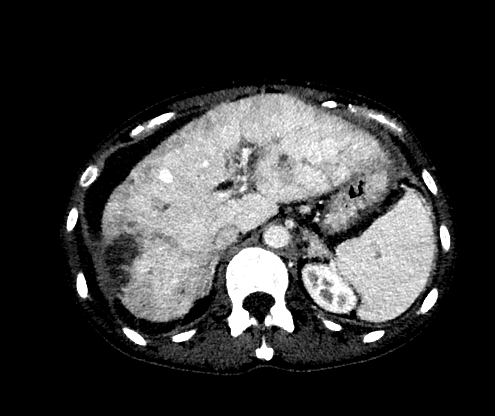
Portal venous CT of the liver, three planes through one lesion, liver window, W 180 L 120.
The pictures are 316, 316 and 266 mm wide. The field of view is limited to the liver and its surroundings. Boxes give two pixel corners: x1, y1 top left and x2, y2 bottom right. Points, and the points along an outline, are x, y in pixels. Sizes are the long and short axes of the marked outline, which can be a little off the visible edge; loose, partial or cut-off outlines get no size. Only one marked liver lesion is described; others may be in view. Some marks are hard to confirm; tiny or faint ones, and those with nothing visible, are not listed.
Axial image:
This slice shows a lobulated hypoattenuating lesion in the right lobe. It is hypoattenuating to the liver parenchyma by about 85 HU (65 versus 150 HU). It shows heterogeneous contrast enhancement, from about 40 to 115 HU. It could be a cluster of lesions or two adjacent lesions that have merged. Position: (118, 255).
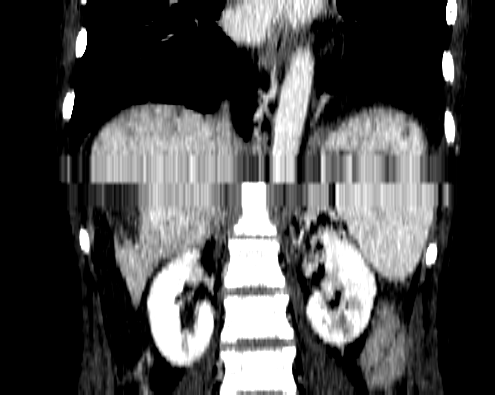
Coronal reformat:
4.1 x 2.8 cm. Its bounding box is x1=102 y1=183 x2=142 y2=243.
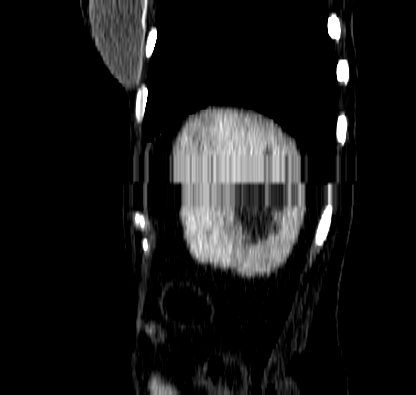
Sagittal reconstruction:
It lies at (255, 208).
IMPRESSION: Lobulated hypoattenuating lesion in the right lobe.